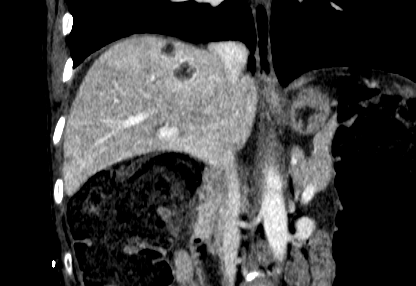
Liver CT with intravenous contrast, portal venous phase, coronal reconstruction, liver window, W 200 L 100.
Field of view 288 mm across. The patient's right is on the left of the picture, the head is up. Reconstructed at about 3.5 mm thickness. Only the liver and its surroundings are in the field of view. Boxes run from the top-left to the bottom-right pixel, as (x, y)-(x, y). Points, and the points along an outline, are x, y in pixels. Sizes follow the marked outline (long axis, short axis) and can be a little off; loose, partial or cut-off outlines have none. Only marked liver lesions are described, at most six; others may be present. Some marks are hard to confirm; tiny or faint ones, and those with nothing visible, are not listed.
On this image: This plane shows two marked liver lesions. (1) Round poorly enhancing, hypoattenuating focal lesion, 14 x 12 mm, in the liver, outline (184, 62) (189, 64) (193, 68) (193, 71) (188, 79) (180, 80) (175, 76) (174, 71). (2) 10 x 10 mm rounded hypoattenuating, poorly enhancing focal lesion in the right liver lobe, outline (167, 42) (172, 43) (174, 46) (174, 53) (172, 55) (162, 53) (162, 48). Lesion 1 is hypoattenuating to the liver parenchyma by about 75 HU (60 versus 135 HU).
Impression: Two liver lesions, the largest 1.4 cm on this plane.